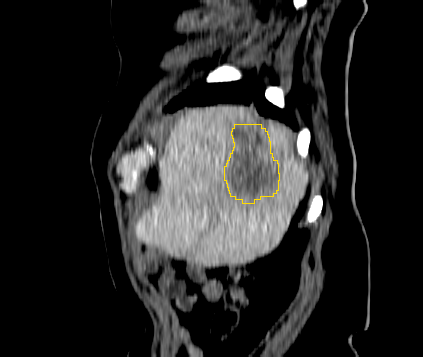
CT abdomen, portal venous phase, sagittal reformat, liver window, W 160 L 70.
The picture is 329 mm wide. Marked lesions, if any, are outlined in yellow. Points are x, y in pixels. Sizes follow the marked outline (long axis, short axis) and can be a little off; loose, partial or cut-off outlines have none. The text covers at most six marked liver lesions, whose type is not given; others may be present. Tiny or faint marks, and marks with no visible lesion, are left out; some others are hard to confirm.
A hypoattenuating mass lesion is seen in the right lobe; it measures about 62 by 42 mm on this plane. It measures about 60 HU against about 90 HU in the liver around it.